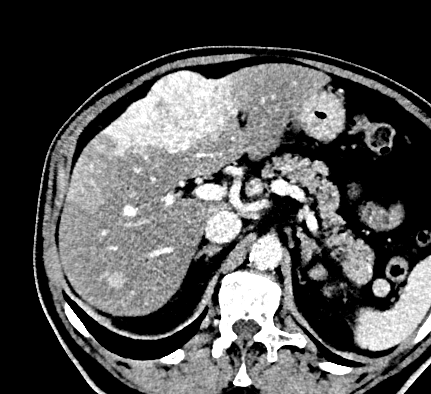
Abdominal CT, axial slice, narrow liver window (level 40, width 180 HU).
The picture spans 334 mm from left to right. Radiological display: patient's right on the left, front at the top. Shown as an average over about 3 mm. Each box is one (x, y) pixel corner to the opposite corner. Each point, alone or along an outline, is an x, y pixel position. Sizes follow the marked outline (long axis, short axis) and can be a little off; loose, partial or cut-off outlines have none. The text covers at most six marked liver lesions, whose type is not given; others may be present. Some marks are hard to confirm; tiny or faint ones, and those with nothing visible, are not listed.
- Findings: At least two marked liver lesions are seen on this slice. (1) Hyperattenuating lesion mostly in the left hepatic lobe, subcapsular, at (182, 100). (2) Hyperattenuating focal lesion, in the right lobe, toward the back, at (115, 280).
- Impression: Multiple liver lesions in both lobes.